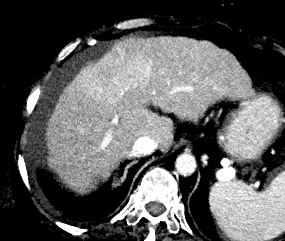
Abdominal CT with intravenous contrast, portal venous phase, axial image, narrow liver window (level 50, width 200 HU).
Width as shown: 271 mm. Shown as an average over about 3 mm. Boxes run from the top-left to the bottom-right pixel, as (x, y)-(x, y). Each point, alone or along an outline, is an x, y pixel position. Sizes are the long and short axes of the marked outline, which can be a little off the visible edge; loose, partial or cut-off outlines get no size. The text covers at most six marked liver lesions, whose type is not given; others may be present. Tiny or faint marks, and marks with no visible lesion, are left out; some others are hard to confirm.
This slice shows a large faintly hyperattenuating mass lesion in the liver. It measures about 100 HU against about 85 HU in the liver around it. Position: (110, 79).